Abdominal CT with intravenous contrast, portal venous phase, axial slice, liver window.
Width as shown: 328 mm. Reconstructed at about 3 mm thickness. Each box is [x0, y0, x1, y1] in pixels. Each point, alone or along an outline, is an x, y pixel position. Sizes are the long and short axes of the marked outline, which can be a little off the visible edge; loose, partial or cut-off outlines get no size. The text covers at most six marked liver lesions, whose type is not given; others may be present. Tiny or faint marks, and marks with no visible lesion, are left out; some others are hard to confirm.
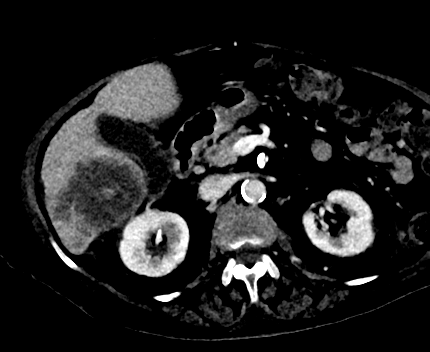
Findings: Large hypoattenuating lesion in the right liver lobe. It is larger on the slices above. Its attenuation is about 50 HU; the adjacent liver is about 110 HU. It is partially enhancing, ranging from about 30 to 85 HU. It lies at (101, 191).
Summary: Large hypoattenuating lesion in the right liver lobe on this slice.